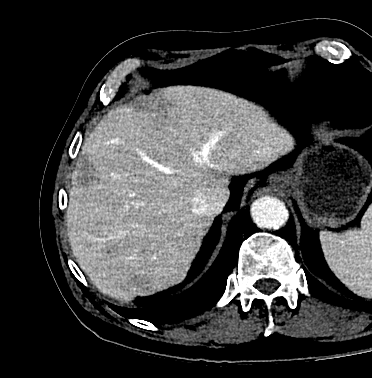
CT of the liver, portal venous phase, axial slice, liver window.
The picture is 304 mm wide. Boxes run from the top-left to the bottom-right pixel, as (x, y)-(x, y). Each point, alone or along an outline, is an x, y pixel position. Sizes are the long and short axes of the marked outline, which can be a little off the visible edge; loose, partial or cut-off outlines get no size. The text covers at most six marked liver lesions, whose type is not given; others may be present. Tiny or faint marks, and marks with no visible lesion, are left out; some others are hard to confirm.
This slice shows at least two marked liver lesions. (1) Lobulated hypoattenuating lesion, in the liver, at (158, 106). It is larger on the slices below. (2) 2.4 x 1.9 cm hypoattenuating focal lesion in the right liver lobe, within (76, 158)-(98, 187). Lesion 1's attenuation is about 90 HU; the adjacent liver is about 110 HU. It may consist of adjoining lesions.